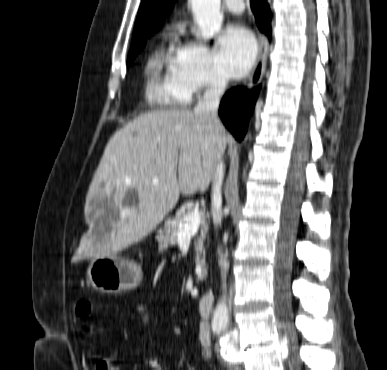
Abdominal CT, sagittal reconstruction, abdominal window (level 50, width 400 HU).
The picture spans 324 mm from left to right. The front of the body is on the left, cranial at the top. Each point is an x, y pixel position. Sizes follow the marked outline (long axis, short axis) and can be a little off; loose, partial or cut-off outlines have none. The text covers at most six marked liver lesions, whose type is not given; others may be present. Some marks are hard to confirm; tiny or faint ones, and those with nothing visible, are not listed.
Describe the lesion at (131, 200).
Hypoattenuating lesion in the left liver lobe, about 18 by 14 mm. It is hypoattenuating to the liver parenchyma by about 100 HU (15 versus 115 HU). It is well defined.
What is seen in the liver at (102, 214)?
Large hypoattenuating lesion in the left liver lobe, subcapsular. Its attenuation is about 55 HU; the adjacent liver is about 115 HU. It is heterogeneous, ranging from about 20 to 105 HU.
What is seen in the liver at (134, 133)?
Hypoattenuating lesion in the left hepatic lobe, about 5 mm. It is too small to characterize.